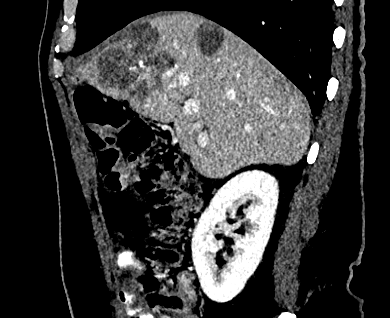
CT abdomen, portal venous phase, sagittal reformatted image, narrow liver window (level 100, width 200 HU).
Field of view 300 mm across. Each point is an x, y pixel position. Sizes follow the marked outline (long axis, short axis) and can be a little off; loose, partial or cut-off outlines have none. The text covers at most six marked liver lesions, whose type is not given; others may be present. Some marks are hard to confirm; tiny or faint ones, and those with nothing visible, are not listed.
Description: This plane shows two marked liver lesions. (1) 61 by 60 mm hypoattenuating lesion in the liver, at (133, 63). (2) 27 by 21 mm poorly enhancing, hypoattenuating lesion in the right liver lobe, at (209, 37). Lesion 1 is hypoattenuating to the liver parenchyma by about 45 HU (70 versus 115 HU). It enhances unevenly, from about 45 to 115 HU.
Conclusion: Multiple liver lesions, up to 6.1 cm here.